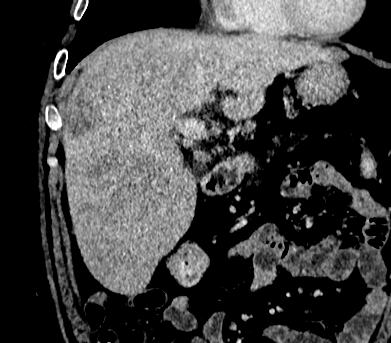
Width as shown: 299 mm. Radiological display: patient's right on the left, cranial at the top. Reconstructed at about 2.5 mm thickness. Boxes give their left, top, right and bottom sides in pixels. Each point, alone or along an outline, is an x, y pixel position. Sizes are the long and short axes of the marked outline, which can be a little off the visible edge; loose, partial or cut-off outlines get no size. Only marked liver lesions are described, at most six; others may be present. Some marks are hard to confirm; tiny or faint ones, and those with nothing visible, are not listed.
CT of the upper abdomen, coronal reformat, liver window.
- Findings: At least two marked liver lesions are seen on this plane. (1) Hypoattenuating lesion, in the right hepatic lobe, at (81, 117). This plane passes near its edge. (2) Slightly hypoattenuating lesion in the right liver lobe, at (103, 167).
- Appearance: Lesion 1 measures about 45 HU against about 65 HU in the liver around it.
- Impression: Multiple liver lesions in the right lobe.